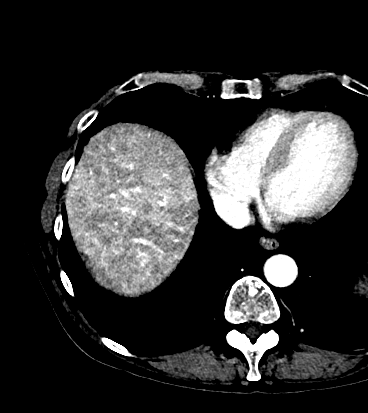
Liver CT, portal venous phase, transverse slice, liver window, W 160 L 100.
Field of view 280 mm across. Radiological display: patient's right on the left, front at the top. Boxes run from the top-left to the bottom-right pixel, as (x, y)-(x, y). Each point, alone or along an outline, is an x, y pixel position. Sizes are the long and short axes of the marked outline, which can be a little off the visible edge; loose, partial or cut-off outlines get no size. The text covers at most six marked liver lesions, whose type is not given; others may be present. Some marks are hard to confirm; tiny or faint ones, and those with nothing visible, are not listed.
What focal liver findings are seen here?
This slice shows a hypoattenuating lesion in the right liver lobe.
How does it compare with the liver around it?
It is hypoattenuating to the liver parenchyma by about 25 HU (100 versus 125 HU).
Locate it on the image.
It lies at (97, 218).